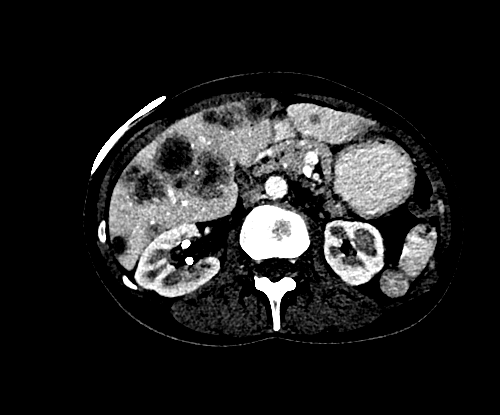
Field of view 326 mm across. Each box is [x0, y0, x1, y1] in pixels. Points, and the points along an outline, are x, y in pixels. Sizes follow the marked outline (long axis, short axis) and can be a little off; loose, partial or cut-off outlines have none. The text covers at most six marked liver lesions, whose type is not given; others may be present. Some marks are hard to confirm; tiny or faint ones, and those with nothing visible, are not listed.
CT abdomen with intravenous contrast, portal venous phase, axial image, liver window, W 160 L 120.
FINDINGS: This slice shows at least four marked liver lesions. (1) Lobulated hypoattenuating lesion, 71 by 37 mm overall, mostly in the right hepatic lobe, outline 171,135 185,138 197,152 210,151 222,155 227,160 231,170 231,180 222,197 207,200 169,187 166,196 160,200 138,204 131,199 124,180 127,169 131,166 150,167 157,148. (2) Lobulated hypoattenuating lesion, in the liver, at (257, 109). It is larger on the slices above. (3) 13 by 12 mm hypoattenuating lesion in the right hepatic lobe, outline 116,236 123,237 127,242 126,249 120,254 112,252 109,247 111,240. (4) Hypoattenuating focal lesion in the right hepatic lobe, at (155, 230). This slice passes near its lower end. Lesion 1 is hypoattenuating to the liver parenchyma by about 70 HU (75 versus 145 HU). It is partially enhancing. Its outline is notched, as when neighboring lesions touch.
IMPRESSION: Multiple liver lesions, up to 7.1 cm here. All are hypoattenuating to the liver.